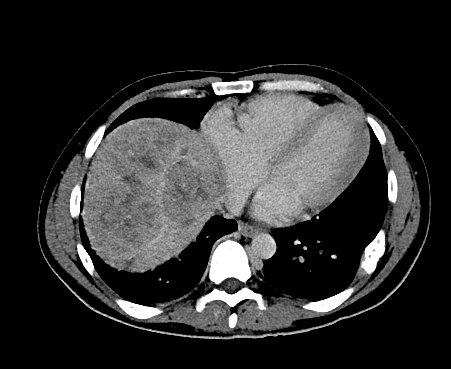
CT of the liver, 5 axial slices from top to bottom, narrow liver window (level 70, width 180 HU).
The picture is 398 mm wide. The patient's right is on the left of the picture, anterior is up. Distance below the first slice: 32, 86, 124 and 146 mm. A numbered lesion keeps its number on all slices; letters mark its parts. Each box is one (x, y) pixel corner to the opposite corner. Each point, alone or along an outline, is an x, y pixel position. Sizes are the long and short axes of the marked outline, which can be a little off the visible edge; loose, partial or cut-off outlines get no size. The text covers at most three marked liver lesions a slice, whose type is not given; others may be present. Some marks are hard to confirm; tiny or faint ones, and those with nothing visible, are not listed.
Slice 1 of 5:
(1) There is a slightly hypoattenuating lesion in the liver, measuring about 133 x 103 mm. Its attenuation is about 65 HU; the adjacent liver is about 80 HU. Location on the image: (83, 122) to (225, 263).
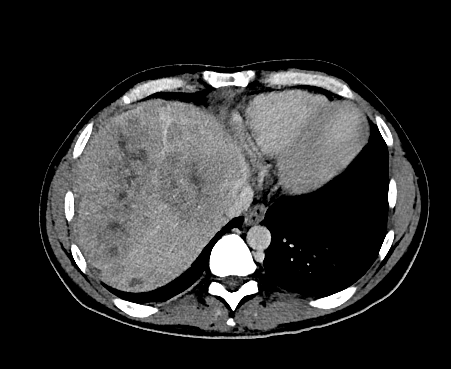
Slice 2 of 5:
Two marked liver lesions are seen on this slice. (1) Large heterogeneous mass lesion in the liver, at (121, 172). (2) Round hypoattenuating focal lesion, 12 x 10 mm, in the right hepatic lobe, toward the back, within (130, 278) to (142, 288). Lesion 1 may consist of adjoining lesions.
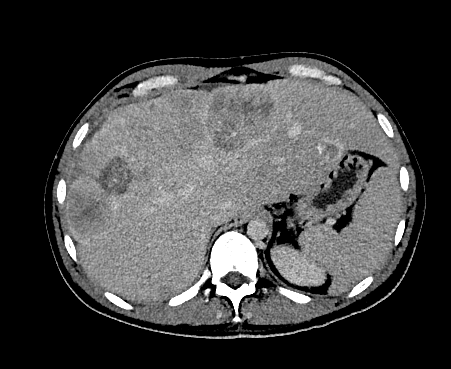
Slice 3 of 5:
At least three marked liver lesions are seen on this slice. (1) Large heterogeneous lesion, in the right lobe, at (103, 194). (3) 65 x 55 mm round slightly hypoattenuating lesion in the left lobe, within (207, 89) to (273, 150). (4) Mildly hypoattenuating lesion in the left lobe, at (331, 151).
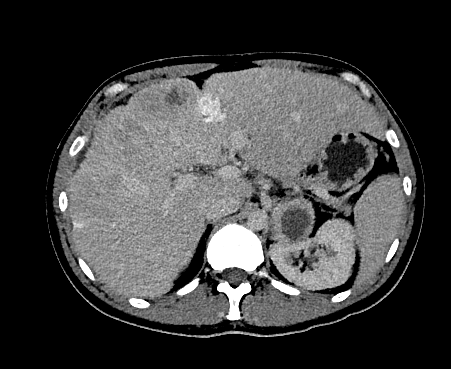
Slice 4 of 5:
At least two marked liver lesions are seen on this slice. (5) Slightly hypoattenuating mass lesion in the liver, at (163, 103). (6) Hyperattenuating lesion in the left hepatic lobe, at (211, 106). Lesion 5's attenuation is about 70 HU; the adjacent liver is about 85 HU.
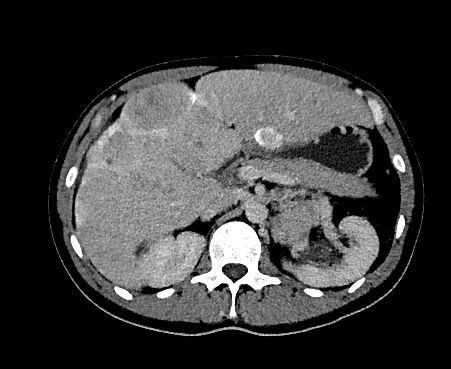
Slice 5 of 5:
At least two marked liver lesions are seen on this slice. (5) Mildly hypoattenuating mass lesion, in the liver, at (150, 110). (7) Oval hyperattenuating lesion, 22 x 17 mm, in the left hepatic lobe, within (256, 128) to (280, 147). Lesion 5 measures about 75 HU against about 85 HU in the liver around it.
IMPRESSION: Seven marked liver lesions are seen on these slices in both lobes.